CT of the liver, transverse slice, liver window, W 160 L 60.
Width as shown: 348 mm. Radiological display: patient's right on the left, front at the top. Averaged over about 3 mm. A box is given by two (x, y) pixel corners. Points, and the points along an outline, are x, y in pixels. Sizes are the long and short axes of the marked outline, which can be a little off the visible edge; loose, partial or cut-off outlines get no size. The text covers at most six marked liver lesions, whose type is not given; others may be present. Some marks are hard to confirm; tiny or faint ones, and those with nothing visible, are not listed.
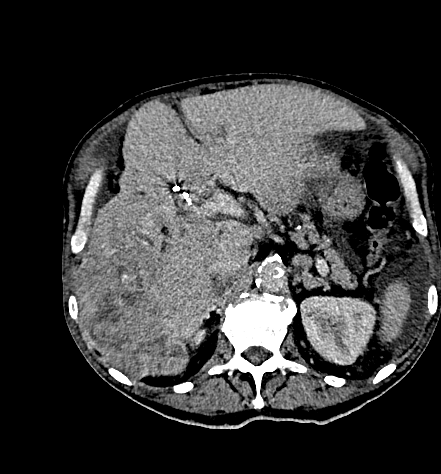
{"findings": "This slice shows at least two marked liver lesions. (1) Large heterogeneous lesion, in the right liver lobe, at (130, 257). (2) Hypoattenuating lesion, in the liver, at (219, 284).", "appearance": "Lesion 1 could be a cluster of lesions or two adjacent lesions that have merged.", "impression": "Multiple liver lesions."}